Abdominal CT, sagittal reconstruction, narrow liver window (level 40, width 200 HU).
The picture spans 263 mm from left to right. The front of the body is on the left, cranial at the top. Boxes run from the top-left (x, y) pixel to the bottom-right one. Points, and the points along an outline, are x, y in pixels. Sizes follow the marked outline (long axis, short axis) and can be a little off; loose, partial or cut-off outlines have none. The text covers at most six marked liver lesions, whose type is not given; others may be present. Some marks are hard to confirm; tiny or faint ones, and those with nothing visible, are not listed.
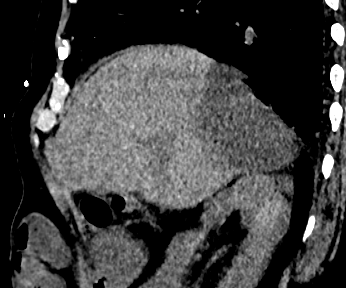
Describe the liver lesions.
A lesion is seen in the right liver lobe; it measures about 9.2 x 5.6 cm on this plane.
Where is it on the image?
Its outline runs through 214,63 223,64 237,71 241,75 241,81 249,91 249,94 264,107 269,108 292,137 292,148 280,164 261,171 232,170 215,156 200,139 196,129 195,117 201,93 206,85 206,74.